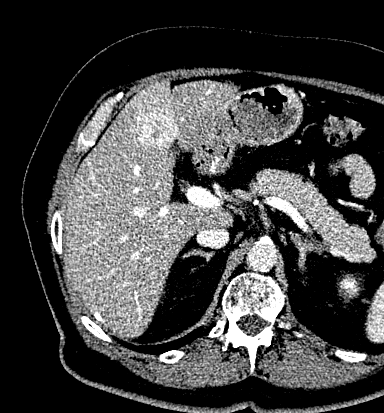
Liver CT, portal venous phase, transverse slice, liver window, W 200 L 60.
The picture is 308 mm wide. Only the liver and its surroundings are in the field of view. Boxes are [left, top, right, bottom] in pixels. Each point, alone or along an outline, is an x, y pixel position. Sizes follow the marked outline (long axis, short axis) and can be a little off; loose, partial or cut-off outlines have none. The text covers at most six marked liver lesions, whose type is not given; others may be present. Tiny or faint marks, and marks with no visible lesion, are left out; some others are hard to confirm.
Findings: There is a hyperattenuating lesion in the liver. Its attenuation is about 125 HU; the adjacent liver is about 90 HU. It lies at (158, 130).
Impression: Hyperattenuating lesion in the liver on this slice.